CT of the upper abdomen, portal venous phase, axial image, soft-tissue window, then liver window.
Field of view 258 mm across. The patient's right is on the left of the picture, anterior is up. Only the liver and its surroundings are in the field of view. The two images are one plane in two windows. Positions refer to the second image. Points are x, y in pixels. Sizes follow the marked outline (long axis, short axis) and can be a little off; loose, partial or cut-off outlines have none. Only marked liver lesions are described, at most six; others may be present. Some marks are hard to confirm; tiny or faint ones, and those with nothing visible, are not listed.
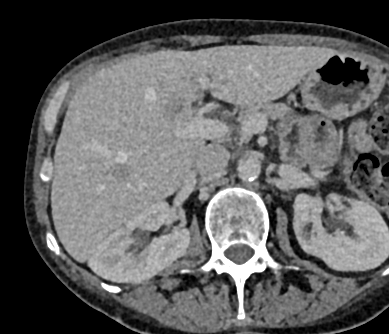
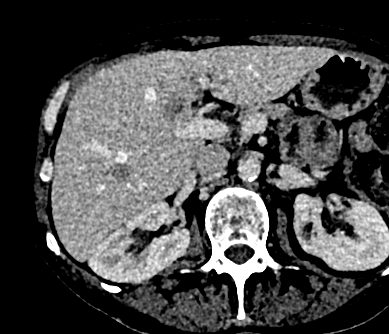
Two marked liver lesions are seen on this slice. (1) 1.7 x 1.4 cm rounded hypoattenuating focal lesion in the liver, at (175, 106). (2) 1.3 x 1.1 cm hypoattenuating focal lesion in the right hepatic lobe, at (121, 172). Lesion 1 is hypoattenuating to the liver parenchyma by about 25 HU (70 versus 95 HU).